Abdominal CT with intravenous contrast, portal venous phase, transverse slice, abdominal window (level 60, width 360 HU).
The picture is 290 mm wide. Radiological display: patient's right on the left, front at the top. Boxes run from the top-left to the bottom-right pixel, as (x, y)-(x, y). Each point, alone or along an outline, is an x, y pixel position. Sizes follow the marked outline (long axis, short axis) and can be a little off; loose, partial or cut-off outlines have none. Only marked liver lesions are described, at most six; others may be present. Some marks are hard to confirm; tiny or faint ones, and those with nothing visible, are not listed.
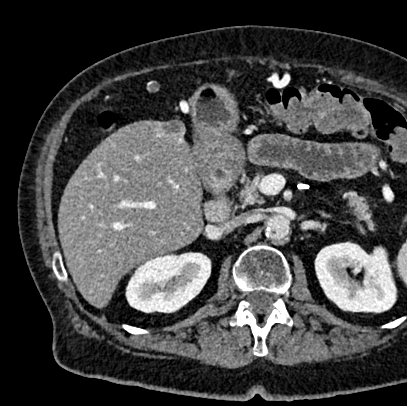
{"findings": "Hypoattenuating lesion in the liver, subcapsular. It is larger on the slices above.", "appearance": "It is hypoattenuating to the liver parenchyma by about 50 HU (35 versus 85 HU).", "position": "It lies at (171, 127).", "impression": "Hypoattenuating lesion in the liver."}